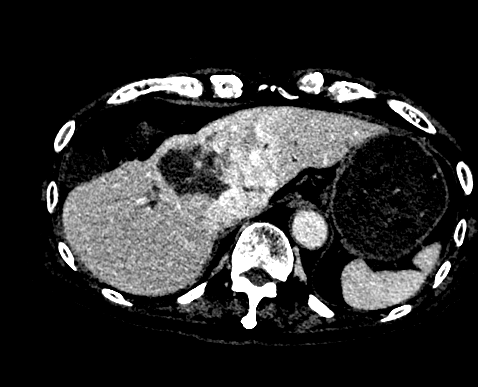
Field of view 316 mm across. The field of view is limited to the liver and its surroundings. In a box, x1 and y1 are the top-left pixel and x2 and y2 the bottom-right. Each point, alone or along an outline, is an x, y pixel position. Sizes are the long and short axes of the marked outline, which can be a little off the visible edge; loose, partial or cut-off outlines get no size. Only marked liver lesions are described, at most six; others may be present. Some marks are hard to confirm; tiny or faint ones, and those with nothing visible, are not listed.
Abdominal CT, portal venous phase, axial image, liver window, W 160 L 110.
{"findings": "This slice shows a large mass with heterogeneous enhancement in the liver.", "appearance": "It ranges from about 40 to 180 HU.", "position": "(229, 169).", "impression": "Large mass with heterogeneous enhancement in the liver on this slice."}